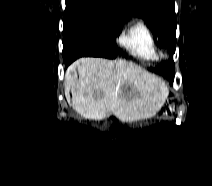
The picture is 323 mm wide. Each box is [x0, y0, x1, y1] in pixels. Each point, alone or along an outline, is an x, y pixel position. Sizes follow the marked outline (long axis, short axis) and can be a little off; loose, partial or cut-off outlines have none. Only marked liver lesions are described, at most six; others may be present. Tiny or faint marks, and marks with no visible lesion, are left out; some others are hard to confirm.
CT abdomen with intravenous contrast, portal venous phase, coronal reformatted image, narrow liver window (level 90, width 150 HU).
On this image: At least two marked liver lesions are seen on this plane. (1) Rounded hypoattenuating lesion, in the left liver lobe, at (127, 91). Only its margin lies in this plane. (2) Rounded hypoattenuating lesion, 20 x 19 mm, mostly in the left hepatic lobe, within [92, 89, 104, 100]. Lesion 1's attenuation is about 90 HU; the adjacent liver is about 120 HU.
Conclusion: Multiple liver lesions in the left lobe.